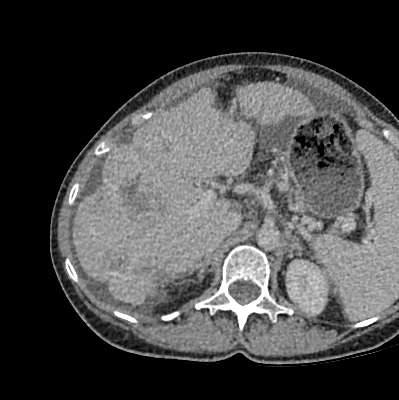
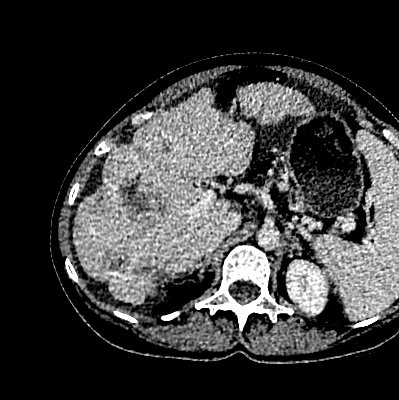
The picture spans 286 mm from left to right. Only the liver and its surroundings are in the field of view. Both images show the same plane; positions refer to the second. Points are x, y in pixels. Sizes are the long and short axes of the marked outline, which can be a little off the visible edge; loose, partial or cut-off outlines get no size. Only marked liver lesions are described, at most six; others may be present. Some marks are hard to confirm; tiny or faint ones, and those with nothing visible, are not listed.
Abdominal CT, portal venous phase, axial image, shown in an abdominal window and a narrow liver window.
On this image: This slice shows at least two marked liver lesions. (1) Hypoattenuating lesion, in the right hepatic lobe, at (138, 202). (2) Ovoid hypoattenuating lesion, 1.6 x 1.1 cm, in the right hepatic lobe, at (114, 263). Lesion 1 measures about 65 HU against about 90 HU in the liver around it. It is partially enhancing, ranging from about 30 to 100 HU.
Impression: Multiple liver lesions in the right lobe.